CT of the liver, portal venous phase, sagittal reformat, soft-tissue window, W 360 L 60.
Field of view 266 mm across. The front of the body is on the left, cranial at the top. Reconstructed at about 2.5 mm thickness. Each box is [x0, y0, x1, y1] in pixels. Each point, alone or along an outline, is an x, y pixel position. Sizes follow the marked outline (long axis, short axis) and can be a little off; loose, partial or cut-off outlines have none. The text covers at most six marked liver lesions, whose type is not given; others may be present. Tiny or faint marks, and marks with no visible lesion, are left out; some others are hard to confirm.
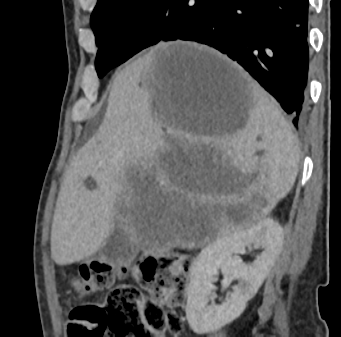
There are three marked areas on this plane; they are parts of two liver lesions. (1a) Hypoattenuating, poorly enhancing part, 121 by 89 mm, mostly in the right hepatic lobe, within [114, 134, 268, 252]. (1b) Hypoattenuating part, 90 by 71 mm, in the right liver lobe, subcapsular, within [143, 44, 254, 137]. (2) 11 by 10 mm rounded hypoattenuating focal lesion in the liver, within [84, 177, 96, 190]. Part 1a is hypoattenuating to the liver parenchyma by about 50 HU (40 versus 90 HU).